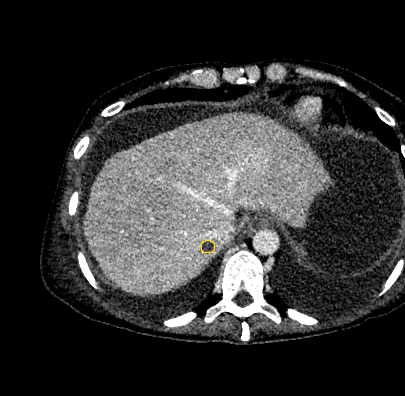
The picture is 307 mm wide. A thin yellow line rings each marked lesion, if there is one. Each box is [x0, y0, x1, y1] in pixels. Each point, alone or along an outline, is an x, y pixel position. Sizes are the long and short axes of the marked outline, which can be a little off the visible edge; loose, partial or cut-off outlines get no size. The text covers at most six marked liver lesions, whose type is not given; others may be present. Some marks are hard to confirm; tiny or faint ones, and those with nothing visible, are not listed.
CT abdomen with intravenous contrast, portal venous phase, transverse slice, liver window, W 200 L 90.
On this image: This slice shows a hypoattenuating, poorly enhancing lesion in the liver, about 10 x 9 mm. It measures about 45 HU against about 120 HU in the liver around it. It is well defined.
IMPRESSION: Hypoattenuating, poorly enhancing lesion, 1.0 cm, in the liver.